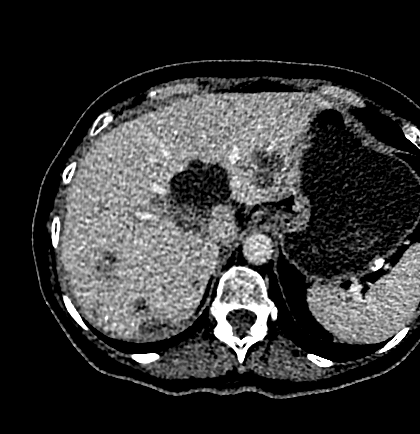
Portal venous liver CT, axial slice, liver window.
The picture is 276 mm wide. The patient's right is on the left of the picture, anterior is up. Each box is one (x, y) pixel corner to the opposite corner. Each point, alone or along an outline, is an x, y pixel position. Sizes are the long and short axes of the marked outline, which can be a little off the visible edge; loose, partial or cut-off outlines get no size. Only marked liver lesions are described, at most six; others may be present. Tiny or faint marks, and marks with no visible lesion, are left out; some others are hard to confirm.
Six focal liver lesions are marked on this slice. (1) Hypoattenuating lesion, 4.9 x 4.2 cm, in the liver, within (166, 160) to (230, 234). (2) 2.7 x 2.3 cm round hypoattenuating lesion mainly in the left lobe, within (251, 150) to (283, 188). (3) Hypoattenuating lesion, 1.7 x 1.2 cm, in the right liver lobe, within (95, 253) to (116, 278). (4) 2.0 x 1.0 cm hypoattenuating, poorly enhancing lesion in the right lobe, toward the back, subcapsular, within (142, 321) to (171, 336). (5) Hypoattenuating focal lesion, 0.9 cm, in the right liver lobe, toward the back, within (134, 300) to (147, 311). (6) Hypoattenuating focal lesion, 0.6 cm, in the liver, within (191, 280) to (200, 289). At this size, lesion 6 is too small to characterize. Lesion 1 is hypoattenuating to the liver parenchyma by about 85 HU (20 versus 105 HU). It is partially enhancing. Its margin is well defined.